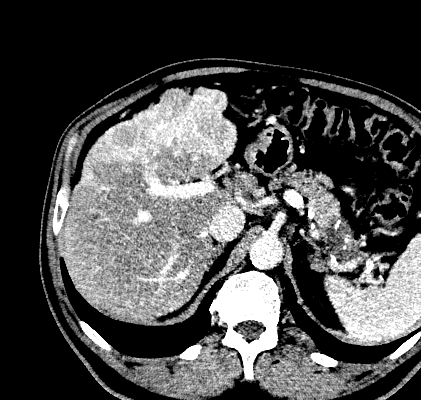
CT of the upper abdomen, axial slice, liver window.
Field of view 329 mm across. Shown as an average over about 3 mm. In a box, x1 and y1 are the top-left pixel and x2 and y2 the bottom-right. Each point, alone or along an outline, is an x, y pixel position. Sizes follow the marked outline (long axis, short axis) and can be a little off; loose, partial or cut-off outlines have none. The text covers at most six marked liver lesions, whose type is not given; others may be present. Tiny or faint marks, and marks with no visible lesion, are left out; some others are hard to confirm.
FINDINGS: This slice shows four marked areas that join into one lesion outside it. (1a) Part mainly in the right lobe, at (106, 168). (1b) 46 x 25 mm part in the liver, within x1=154 y1=146 x2=212 y2=179. (1c) Ovoid part, 29 x 21 mm, in the liver, subcapsular, within x1=160 y1=88 x2=189 y2=123. (1d) Oval part, 25 x 19 mm, in the left lobe, within x1=198 y1=115 x2=227 y2=143. Part 1a could be a cluster of lesions or two adjacent lesions that have merged.